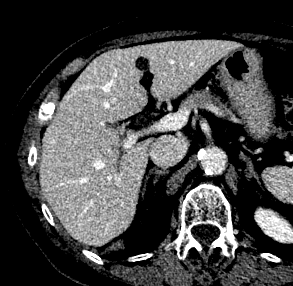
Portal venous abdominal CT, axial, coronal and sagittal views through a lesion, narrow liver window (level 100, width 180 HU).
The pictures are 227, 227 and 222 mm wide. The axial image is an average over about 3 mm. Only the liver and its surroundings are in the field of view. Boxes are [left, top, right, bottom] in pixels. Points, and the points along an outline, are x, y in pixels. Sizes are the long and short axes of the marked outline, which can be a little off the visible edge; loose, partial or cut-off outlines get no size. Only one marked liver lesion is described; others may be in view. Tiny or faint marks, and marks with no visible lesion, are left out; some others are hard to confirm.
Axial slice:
There is a round hypoattenuating focal lesion in the liver, measuring about 12 by 11 mm. It measures about 10 HU against about 125 HU in the liver around it. Its margin is well defined. Position: [135, 57, 148, 70].
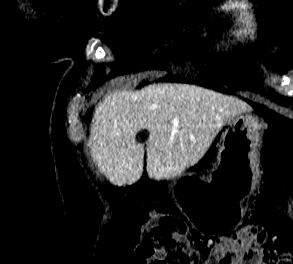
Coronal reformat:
13 by 10 mm. Its bounding box is [135, 129, 149, 143].
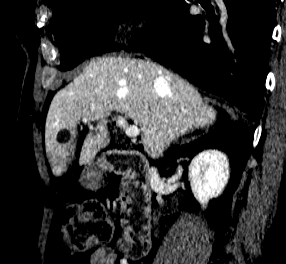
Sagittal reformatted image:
12 by 11 mm. Its bounding box is [57, 129, 70, 143].
Conclusion: Round hypoattenuating focal lesion in the liver.